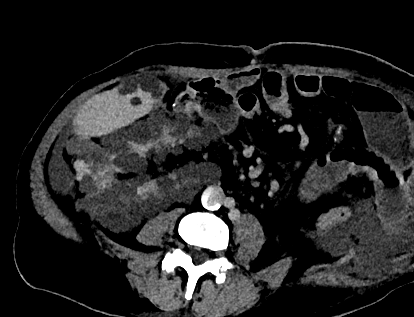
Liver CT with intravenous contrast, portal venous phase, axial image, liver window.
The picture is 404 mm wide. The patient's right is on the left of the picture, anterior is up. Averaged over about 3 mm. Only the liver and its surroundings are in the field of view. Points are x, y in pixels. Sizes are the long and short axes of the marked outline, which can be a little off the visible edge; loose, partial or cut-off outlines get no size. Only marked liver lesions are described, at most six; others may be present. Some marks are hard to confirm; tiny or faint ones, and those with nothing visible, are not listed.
This slice shows three marked areas that join into one lesion outside it. (1a) Hypoattenuating part in the liver, at (153, 86). This slice passes near its lower end. (1b) Oval hypoattenuating part in the liver, at (129, 87). It is larger on the slices above. (1c) Hypoattenuating part in the liver, at (135, 100). This slice passes near its lower end. Part 1a is hypoattenuating to the liver parenchyma by about 70 HU (10 versus 80 HU).